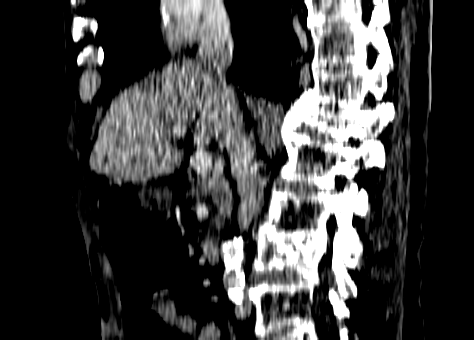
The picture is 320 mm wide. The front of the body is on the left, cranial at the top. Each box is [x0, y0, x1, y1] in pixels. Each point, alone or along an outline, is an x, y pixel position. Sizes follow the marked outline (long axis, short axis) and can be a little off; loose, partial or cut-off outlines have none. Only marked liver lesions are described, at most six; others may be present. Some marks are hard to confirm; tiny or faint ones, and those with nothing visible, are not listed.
Abdominal CT with intravenous contrast, portal venous phase, sagittal reformat, liver window.
Hypoattenuating lesion in the left lobe. It is hypoattenuating to the liver parenchyma by about 25 HU (85 versus 110 HU). Location on the image: (153, 84).